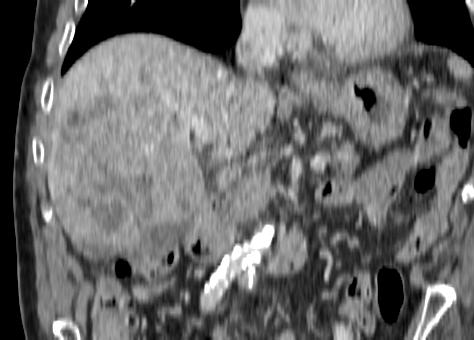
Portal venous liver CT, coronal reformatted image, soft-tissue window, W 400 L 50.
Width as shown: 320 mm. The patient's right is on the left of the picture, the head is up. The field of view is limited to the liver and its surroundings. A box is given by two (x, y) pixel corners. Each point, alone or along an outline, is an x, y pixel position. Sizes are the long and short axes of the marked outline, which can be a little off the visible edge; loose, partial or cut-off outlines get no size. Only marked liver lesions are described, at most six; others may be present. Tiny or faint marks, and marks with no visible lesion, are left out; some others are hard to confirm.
Large hypoattenuating mass lesion in the right liver lobe. Its attenuation is about 85 HU; the adjacent liver is about 120 HU. It enhances only in part, measuring from about 35 to 115 HU. Location on the image: (125, 182).